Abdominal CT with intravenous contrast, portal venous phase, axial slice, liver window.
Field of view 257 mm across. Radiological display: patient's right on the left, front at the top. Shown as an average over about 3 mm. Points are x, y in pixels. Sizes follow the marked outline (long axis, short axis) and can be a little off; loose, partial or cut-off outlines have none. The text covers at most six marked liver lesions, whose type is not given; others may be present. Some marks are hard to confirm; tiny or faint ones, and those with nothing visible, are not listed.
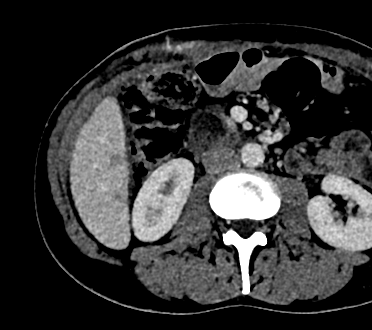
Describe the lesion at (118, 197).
Hypoattenuating lesion in the right liver lobe, about 0.6 cm. At this size it is too small to characterize.
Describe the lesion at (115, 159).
Hypoattenuating lesion in the right hepatic lobe, about 0.9 cm. It is too small to characterize.